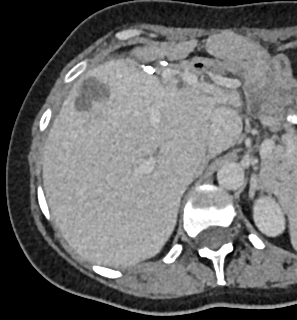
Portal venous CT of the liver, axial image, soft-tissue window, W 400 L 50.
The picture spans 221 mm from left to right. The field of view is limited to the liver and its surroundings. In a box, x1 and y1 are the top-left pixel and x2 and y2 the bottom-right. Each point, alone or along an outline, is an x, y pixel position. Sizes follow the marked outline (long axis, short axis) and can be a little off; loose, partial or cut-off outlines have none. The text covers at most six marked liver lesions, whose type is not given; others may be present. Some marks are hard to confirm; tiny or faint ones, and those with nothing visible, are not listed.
FINDINGS: An ovoid hypoattenuating lesion is seen in the right lobe, anteriorly. This slice passes near its lower end. Its attenuation is about 35 HU; the adjacent liver is about 110 HU. It is well defined. Location on the image: (91, 91).
Summary: Ovoid hypoattenuating lesion in the right lobe.